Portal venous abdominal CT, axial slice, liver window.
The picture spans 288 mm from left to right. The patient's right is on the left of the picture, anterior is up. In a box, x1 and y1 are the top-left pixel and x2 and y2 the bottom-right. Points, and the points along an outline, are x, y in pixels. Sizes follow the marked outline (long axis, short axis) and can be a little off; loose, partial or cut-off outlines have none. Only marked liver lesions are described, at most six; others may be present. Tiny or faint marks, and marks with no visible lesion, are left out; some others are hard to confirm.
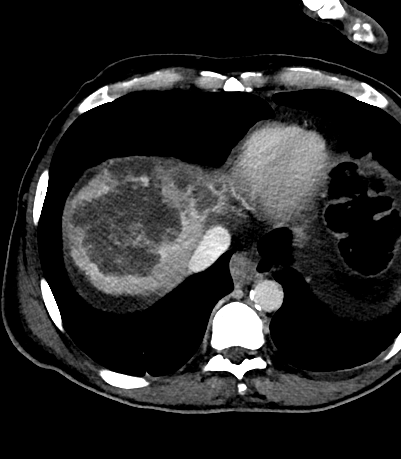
Description: This slice shows a hypoattenuating, poorly enhancing lesion in the liver, abutting the liver capsule, about 119 by 72 mm overall. It is hypoattenuating to the liver parenchyma by about 55 HU (45 versus 100 HU). Its outline is notched, as when neighboring lesions touch. Its edge follows 125,158 200,171 226,167 214,184 215,205 205,212 190,208 182,216 179,233 158,247 159,260 147,275 103,273 89,259 84,232 71,219 79,204 116,185 107,164.
IMPRESSION: Hypoattenuating, poorly enhancing lesion in the liver, up to 11.9 cm here.